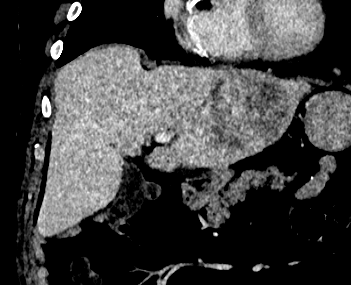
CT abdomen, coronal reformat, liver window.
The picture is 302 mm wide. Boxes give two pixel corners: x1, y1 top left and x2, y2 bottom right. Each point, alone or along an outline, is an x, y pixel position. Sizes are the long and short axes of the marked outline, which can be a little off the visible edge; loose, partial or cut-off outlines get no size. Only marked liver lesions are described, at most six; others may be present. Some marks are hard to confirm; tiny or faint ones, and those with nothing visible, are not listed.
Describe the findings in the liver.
There is a rounded hypoattenuating mass in the left lobe, measuring about 80 x 72 mm.
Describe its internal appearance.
It measures about 80 HU against about 100 HU in the liver around it.
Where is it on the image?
Its outline runs through 235,70 257,71 277,79 289,94 292,112 288,124 275,140 267,143 252,143 249,148 239,150 234,155 228,155 224,150 214,147 209,140 209,130 214,121 208,111 208,104 214,78 222,77 227,72.